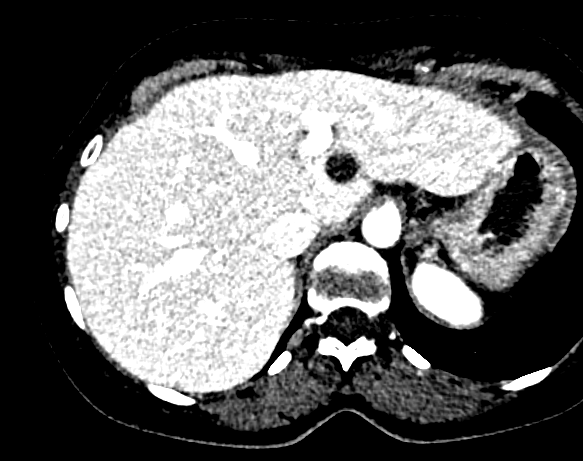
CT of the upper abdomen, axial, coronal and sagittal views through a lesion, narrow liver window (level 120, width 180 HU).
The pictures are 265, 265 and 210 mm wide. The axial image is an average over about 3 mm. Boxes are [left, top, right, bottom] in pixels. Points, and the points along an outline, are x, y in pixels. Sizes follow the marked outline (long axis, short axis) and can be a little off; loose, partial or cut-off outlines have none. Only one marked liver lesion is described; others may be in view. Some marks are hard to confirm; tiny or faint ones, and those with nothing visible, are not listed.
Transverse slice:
Rounded hypoattenuating lesion in the liver, about 15 by 14 mm. Its attenuation is about 40 HU; the adjacent liver is about 200 HU. It is well defined. Position: [326, 152, 358, 182].
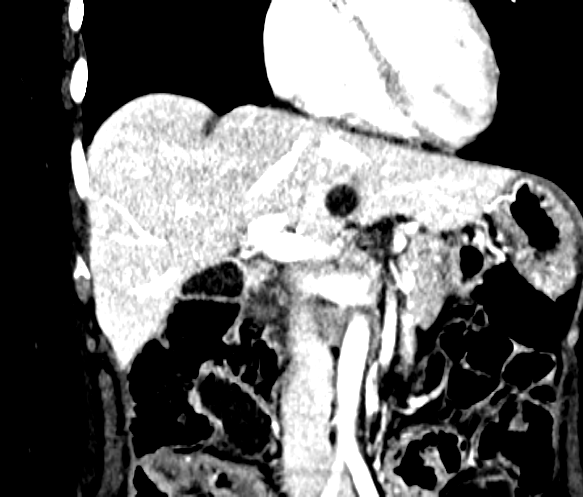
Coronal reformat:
17 by 15 mm. Position: [326, 185, 358, 217].
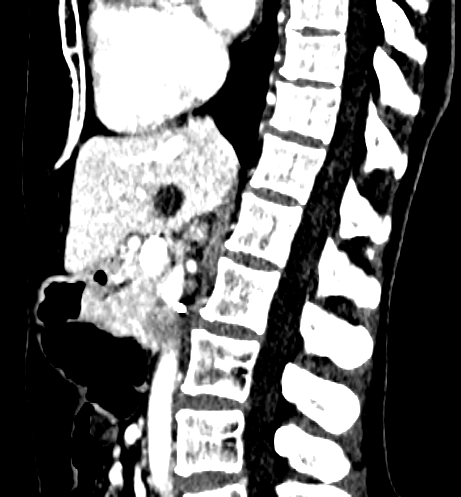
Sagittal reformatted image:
17 by 14 mm. Location on the image: [152, 185, 182, 217].
Summary: The lesion is 1.5 x 1.4 x 1.6 cm in extent (transverse x anteroposterior x craniocaudal), about 1.9 mL.